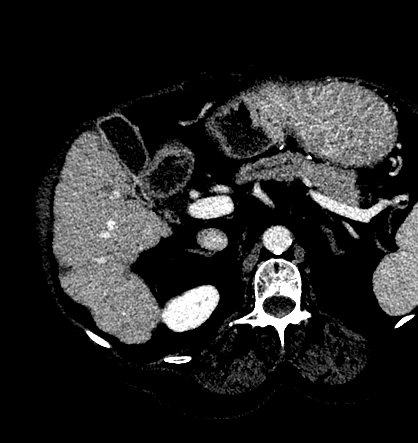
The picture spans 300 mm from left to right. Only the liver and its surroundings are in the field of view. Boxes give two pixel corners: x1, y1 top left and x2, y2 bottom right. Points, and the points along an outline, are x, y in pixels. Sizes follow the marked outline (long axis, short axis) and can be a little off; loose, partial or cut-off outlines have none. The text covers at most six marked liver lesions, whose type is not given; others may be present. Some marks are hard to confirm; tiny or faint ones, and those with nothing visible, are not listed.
Liver CT with intravenous contrast, portal venous phase, axial image, narrow liver window (level 110, width 180 HU).
- Findings: This slice shows a hypoattenuating lesion in the right hepatic lobe.
- Position: (65, 270).
- Impression: Hypoattenuating lesion in the right hepatic lobe.